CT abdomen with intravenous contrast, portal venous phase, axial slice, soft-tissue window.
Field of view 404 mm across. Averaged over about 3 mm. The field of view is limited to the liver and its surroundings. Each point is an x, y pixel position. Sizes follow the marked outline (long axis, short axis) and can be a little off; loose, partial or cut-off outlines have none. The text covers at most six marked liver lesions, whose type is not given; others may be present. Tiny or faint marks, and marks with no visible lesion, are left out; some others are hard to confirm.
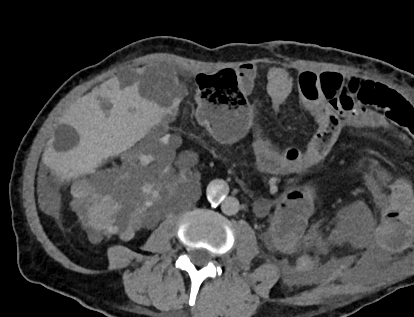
- Findings: This slice shows four marked liver lesions. (1) Large lobulated hypoattenuating lesion, mainly in the left lobe, subcapsular, at (161, 86). This slice passes near its lower end. (2) Round hypoattenuating lesion, 2.9 x 2.7 cm, in the right lobe, at (66, 138). (3) Ovoid hypoattenuating focal lesion, 1.9 x 1.2 cm, in the right hepatic lobe, anteriorly, at (106, 106). (4) Hypoattenuating focal lesion in the liver, at (132, 110). This slice passes near its upper end.
- Appearance: Lesion 1 is hypoattenuating to the liver parenchyma by about 65 HU (15 versus 80 HU). It could be a cluster of lesions or two adjacent lesions that have merged.
- Impression: Multiple liver lesions in both lobes. All are hypoattenuating to the liver.